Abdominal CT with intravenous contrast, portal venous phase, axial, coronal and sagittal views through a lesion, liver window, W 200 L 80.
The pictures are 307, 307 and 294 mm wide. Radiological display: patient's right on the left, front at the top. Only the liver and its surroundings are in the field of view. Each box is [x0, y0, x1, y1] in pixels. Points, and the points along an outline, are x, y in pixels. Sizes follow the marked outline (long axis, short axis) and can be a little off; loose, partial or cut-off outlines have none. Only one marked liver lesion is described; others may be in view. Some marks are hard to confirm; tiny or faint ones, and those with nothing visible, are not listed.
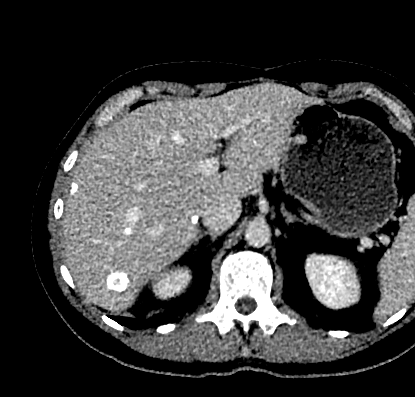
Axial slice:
A round markedly hyperattenuating lesion is seen in the right lobe, toward the back; it measures about 15 x 14 mm on this slice. A markedly hyperattenuating focus of over 300 HU lies within it at (123, 278). Position: [108, 273, 127, 290].
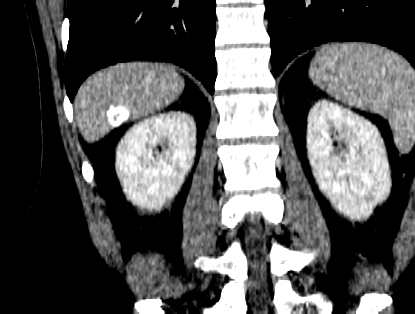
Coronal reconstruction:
16 x 15 mm. It lies within [108, 105, 127, 126].
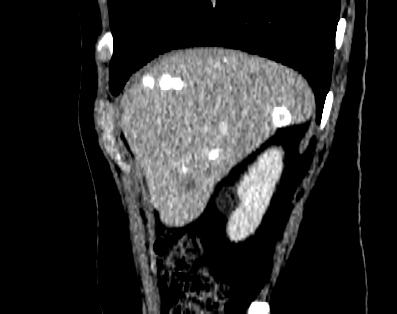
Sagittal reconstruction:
16 x 14 mm. Position: [273, 105, 290, 126].
IMPRESSION: The lesion is 1.5 x 1.3 x 1.6 cm in extent (transverse x anteroposterior x craniocaudal), about 1.6 mL.